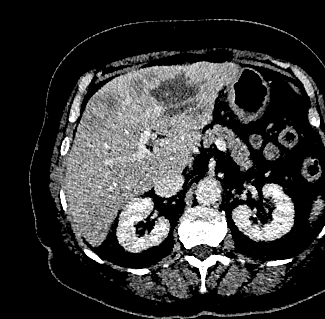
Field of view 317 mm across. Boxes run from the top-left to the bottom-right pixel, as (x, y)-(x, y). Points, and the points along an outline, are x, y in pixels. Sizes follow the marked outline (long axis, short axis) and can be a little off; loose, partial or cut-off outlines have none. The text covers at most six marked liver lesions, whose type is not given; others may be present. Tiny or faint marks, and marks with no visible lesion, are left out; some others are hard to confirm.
CT of the upper abdomen with intravenous contrast, portal venous phase, axial image, narrow liver window (level 60, width 160 HU).
There are at least three marked areas on this slice; they are parts of at least two liver lesions. (1a) 58 by 46 mm hypoattenuating, poorly enhancing part mainly in the left lobe, outline (179, 73) (183, 73) (191, 83) (196, 84) (199, 88) (198, 100) (199, 103) (204, 107) (204, 111) (194, 119) (190, 118) (184, 112) (176, 114) (171, 117) (168, 117) (164, 115) (162, 107) (149, 94) (149, 91) (154, 88) (161, 81) (168, 78) (171, 78). (2) Mildly hypoattenuating lesion mainly in the right lobe, subcapsular, at (101, 110). (1b) 15 by 13 mm rounded hypoattenuating part in the liver, outline (134, 80) (140, 80) (143, 84) (142, 90) (139, 94) (133, 91) (130, 87) (131, 82). Part 1a measures about 35 HU against about 80 HU in the liver around it.